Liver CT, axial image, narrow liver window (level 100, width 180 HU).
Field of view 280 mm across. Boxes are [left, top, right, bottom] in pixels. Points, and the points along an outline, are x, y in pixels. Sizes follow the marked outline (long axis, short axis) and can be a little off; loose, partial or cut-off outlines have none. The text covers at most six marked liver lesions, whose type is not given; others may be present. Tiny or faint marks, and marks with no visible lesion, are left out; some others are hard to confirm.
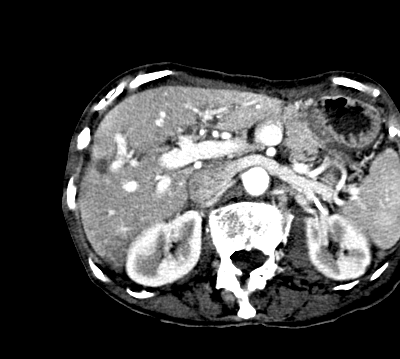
Description: This slice shows a hypoattenuating lesion in the right hepatic lobe, about 1.1 x 1.1 cm. Its attenuation is about 70 HU; the adjacent liver is about 120 HU. Its outline runs through 100,159 105,159 110,163 109,170 103,174 98,172 96,169 96,163.
IMPRESSION: Hypoattenuating lesion in the right hepatic lobe, 1.1 cm on this slice.